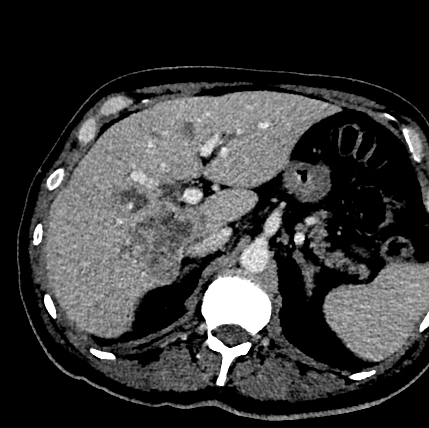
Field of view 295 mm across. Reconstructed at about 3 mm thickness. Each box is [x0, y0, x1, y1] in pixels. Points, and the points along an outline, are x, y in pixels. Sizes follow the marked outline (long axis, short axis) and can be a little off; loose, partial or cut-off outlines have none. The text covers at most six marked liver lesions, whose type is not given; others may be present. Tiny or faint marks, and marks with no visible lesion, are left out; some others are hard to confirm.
Liver CT with intravenous contrast, portal venous phase, axial image, narrow liver window (level 80, width 200 HU).
This slice shows three marked liver lesions. (1) 51 x 41 mm hypoattenuating mass mostly in the right hepatic lobe, within [131, 207, 202, 279]. (2) Hypoattenuating, poorly enhancing focal lesion, 21 x 17 mm, in the right hepatic lobe, within [120, 186, 148, 211]. (3) Rounded hypoattenuating lesion in the liver, at (186, 130). This slice passes near its lower end. Lesion 1 measures about 65 HU against about 90 HU in the liver around it.